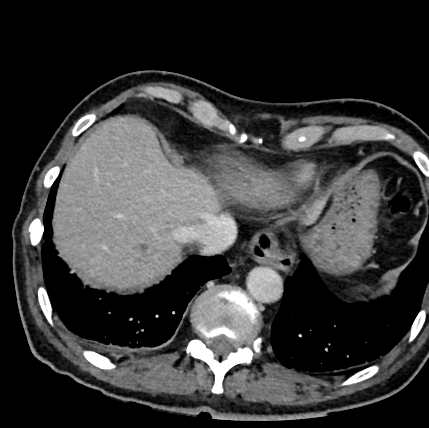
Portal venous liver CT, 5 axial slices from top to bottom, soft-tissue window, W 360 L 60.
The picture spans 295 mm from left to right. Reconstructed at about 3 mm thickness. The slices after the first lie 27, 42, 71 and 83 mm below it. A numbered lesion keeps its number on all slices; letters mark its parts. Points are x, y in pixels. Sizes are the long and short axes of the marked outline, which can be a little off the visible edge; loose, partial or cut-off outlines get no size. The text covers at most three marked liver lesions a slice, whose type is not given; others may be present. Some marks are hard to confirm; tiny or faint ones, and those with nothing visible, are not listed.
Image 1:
(1) Hypoattenuating focal lesion in the right liver lobe, about 6 mm. It is too small to characterize. Location on the image: (143, 247).
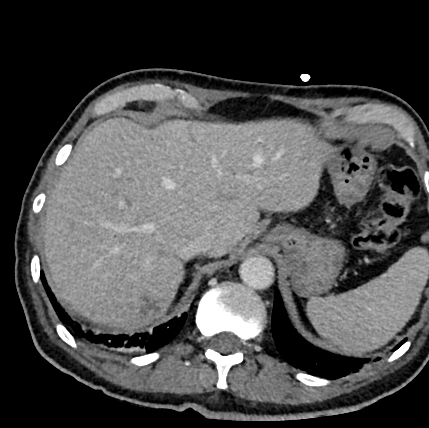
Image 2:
(2) Poorly enhancing, hypoattenuating lesion in the right liver lobe, toward the back, about 17 x 15 mm. It is hypoattenuating to the liver parenchyma by about 35 HU (45 versus 80 HU).
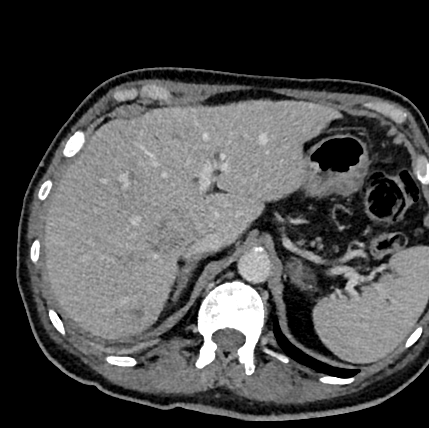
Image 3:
Three focal liver lesions are marked on this slice. (3) 35 x 27 mm hypoattenuating lesion in the liver, at (173, 235). (4) Slightly hypoattenuating focal lesion, in the liver, at (182, 130). It is larger on the slices below. (5) Hypoattenuating lesion, 7 mm, in the right lobe, toward the back, at (137, 312). At this size, lesion 5 is too small to characterize. Lesion 3 is hypoattenuating to the liver parenchyma by about 20 HU (75 versus 95 HU).
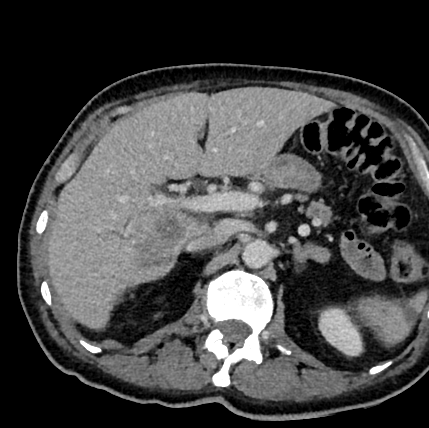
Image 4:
(3) Ovoid hypoattenuating mass lesion mainly in the right lobe, about 49 x 38 mm. Its attenuation is about 65 HU; the adjacent liver is about 90 HU. It is partially enhancing, ranging from about 35 to 95 HU.
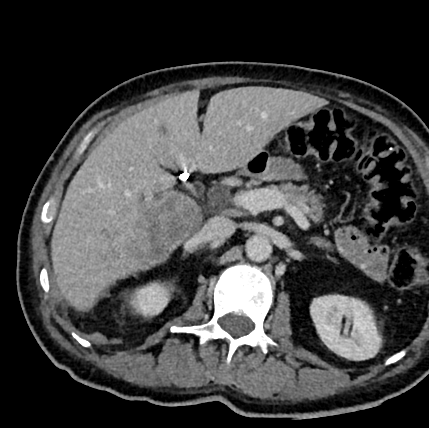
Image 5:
Two focal liver lesions are marked on this slice. (3) Ovoid hypoattenuating, poorly enhancing mass lesion, 58 x 37 mm, mainly in the right lobe, abutting the liver capsule, at (164, 223). (6) Hypoattenuating lesion, 7 mm, in the liver, at (162, 129). Lesion 6 is too small to characterize. Lesion 3 measures about 60 HU against about 95 HU in the liver around it.
Summary: These slices show six marked liver lesions. The largest has a longest axial diameter of 58 mm over all slices, spans 89 mm from top to bottom and holds about 88 mL.